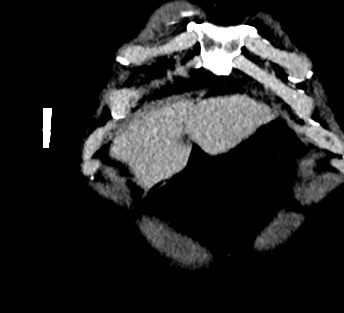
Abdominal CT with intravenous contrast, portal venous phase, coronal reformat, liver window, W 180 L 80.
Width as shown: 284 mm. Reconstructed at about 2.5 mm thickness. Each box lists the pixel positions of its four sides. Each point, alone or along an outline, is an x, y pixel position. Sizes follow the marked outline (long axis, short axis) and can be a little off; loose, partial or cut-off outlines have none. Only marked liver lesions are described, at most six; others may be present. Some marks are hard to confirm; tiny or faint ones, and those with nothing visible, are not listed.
- Findings: A hypoattenuating focal lesion is seen in the left hepatic lobe; it measures about 1.2 x 0.8 cm on this plane.
- Appearance: It is hypoattenuating to the liver parenchyma by about 65 HU (35 versus 100 HU).
- Position: Its edge follows (183, 133) (188, 133) (191, 140) (190, 145) (184, 145) (182, 143) (181, 136).
- Impression: Hypoattenuating focal lesion, 1.2 cm, in the left hepatic lobe.